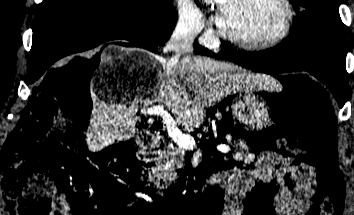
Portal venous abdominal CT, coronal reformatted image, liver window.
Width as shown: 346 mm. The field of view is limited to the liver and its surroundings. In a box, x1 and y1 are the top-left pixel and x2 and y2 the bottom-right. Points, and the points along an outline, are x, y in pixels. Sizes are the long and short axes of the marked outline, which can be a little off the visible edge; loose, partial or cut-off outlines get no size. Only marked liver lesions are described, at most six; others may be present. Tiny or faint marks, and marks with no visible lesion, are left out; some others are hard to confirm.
Findings: There is a rounded hypoattenuating, poorly enhancing lesion in the liver, subcapsular, measuring about 72 x 61 mm. It measures about 35 HU against about 100 HU in the liver around it. Its bounding box is x1=92 y1=46 x2=162 y2=105.
Summary: Rounded hypoattenuating, poorly enhancing lesion in the liver, 7.2 cm on this plane.